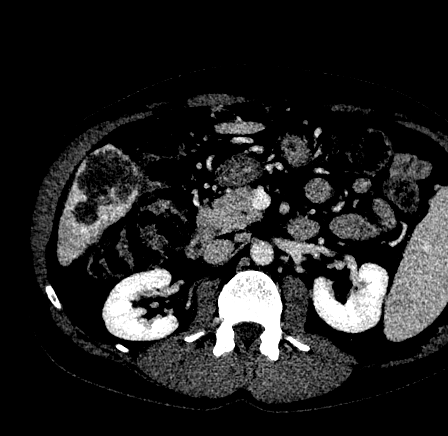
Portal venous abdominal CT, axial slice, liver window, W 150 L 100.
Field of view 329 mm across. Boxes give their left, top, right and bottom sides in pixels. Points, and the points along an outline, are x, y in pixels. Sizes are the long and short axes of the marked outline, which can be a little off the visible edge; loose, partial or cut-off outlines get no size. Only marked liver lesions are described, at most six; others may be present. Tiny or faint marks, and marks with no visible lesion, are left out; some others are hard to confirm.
Lobulated hypoattenuating lesion in the right liver lobe. This slice passes near its lower end. It measures about 40 HU against about 115 HU in the liver around it. It is partially enhancing. It may consist of adjoining lesions. Position: (107, 176).